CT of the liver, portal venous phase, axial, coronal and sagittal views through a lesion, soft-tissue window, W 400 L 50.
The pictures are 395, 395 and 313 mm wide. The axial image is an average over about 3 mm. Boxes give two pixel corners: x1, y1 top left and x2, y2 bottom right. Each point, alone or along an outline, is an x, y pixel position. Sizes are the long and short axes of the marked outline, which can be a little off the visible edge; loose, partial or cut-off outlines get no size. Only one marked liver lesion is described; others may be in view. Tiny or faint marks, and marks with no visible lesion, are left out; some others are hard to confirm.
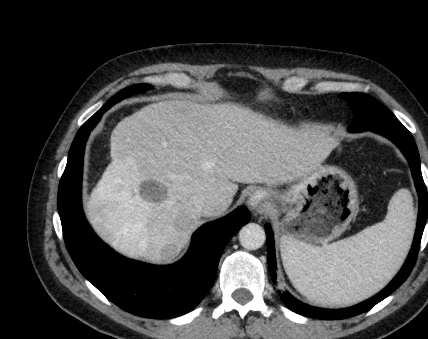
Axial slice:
This slice shows a hypoattenuating focal lesion in the right lobe, toward the back, about 20 by 16 mm. It is hypoattenuating to the liver parenchyma by about 25 HU (90 versus 115 HU). Its outline runs through 179,215 188,215 193,219 193,224 188,230 178,231 175,229 173,225 173,221.
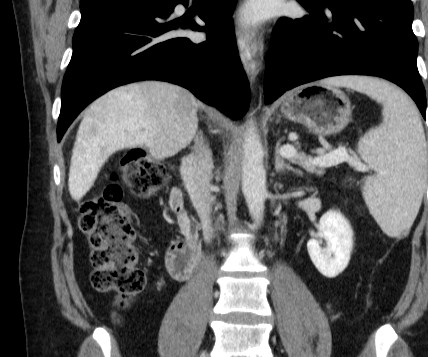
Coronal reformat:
22 by 19 mm. Its outline runs through 180,91 187,92 192,101 193,109 189,113 180,114 177,113 174,109 173,105 175,100 178,97 178,93.
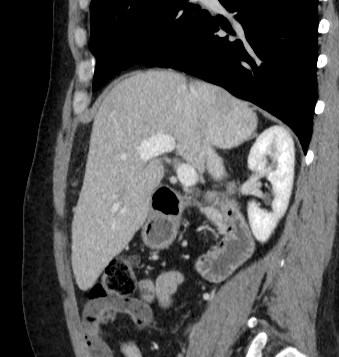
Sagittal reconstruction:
23 by 16 mm. Its outline runs through 218,91 224,92 231,100 231,109 225,114 220,114 215,109 216,92.
Conclusion: The lesion has a longest axial diameter of 20 mm over all slices, spans 22 mm from top to bottom and holds about 3.4 mL.